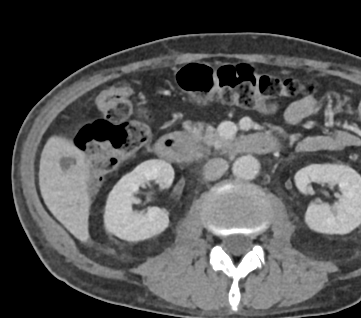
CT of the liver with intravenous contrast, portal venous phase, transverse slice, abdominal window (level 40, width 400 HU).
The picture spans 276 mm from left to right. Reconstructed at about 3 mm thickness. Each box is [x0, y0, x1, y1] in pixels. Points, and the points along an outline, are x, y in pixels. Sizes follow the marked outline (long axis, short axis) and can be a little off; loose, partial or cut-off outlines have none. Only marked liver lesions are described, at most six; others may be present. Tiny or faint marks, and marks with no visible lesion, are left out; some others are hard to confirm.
A rounded hypoattenuating lesion is seen in the right lobe; it measures about 1.5 x 1.2 cm on this slice. It measures about 20 HU against about 100 HU in the liver around it. It is well circumscribed. Position: [59, 156, 76, 172].